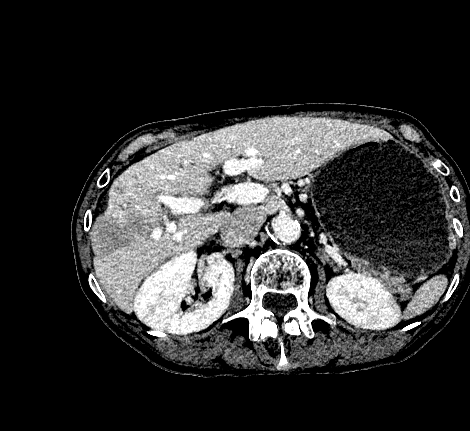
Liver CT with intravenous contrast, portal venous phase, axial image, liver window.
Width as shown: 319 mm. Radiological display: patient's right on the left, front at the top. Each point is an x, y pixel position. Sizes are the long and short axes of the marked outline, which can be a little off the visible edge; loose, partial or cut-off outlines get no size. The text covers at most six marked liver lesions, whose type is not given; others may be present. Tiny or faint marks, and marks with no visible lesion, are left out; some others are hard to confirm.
This slice shows an oval hypoattenuating mass in the right lobe, about 36 x 22 mm. It is hypoattenuating to the liver parenchyma by about 25 HU (85 versus 110 HU).